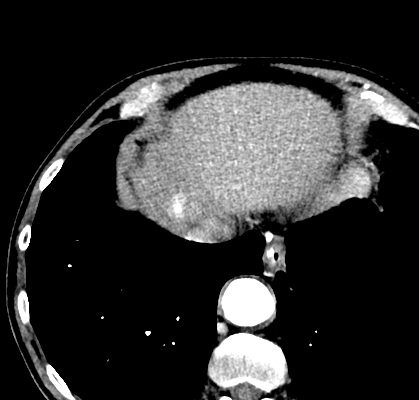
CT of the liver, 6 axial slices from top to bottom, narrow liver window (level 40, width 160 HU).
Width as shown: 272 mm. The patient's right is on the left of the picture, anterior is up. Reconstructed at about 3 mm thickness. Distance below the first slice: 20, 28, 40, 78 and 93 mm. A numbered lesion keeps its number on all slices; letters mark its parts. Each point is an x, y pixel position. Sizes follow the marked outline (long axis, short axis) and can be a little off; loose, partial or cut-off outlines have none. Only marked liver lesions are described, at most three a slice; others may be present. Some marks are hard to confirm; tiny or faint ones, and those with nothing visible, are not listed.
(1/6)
(1) There is a hyperattenuating lesion in the liver, measuring about 16 by 9 mm. It is hyperattenuating to the liver parenchyma by about 55 HU (110 versus 55 HU).
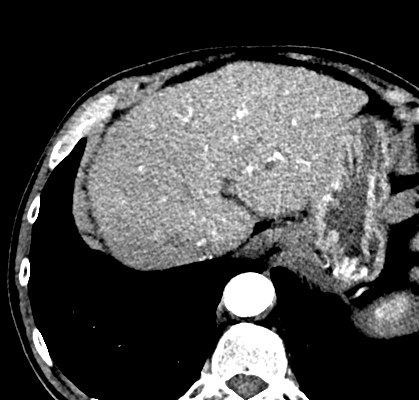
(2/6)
(2) There is a hypoattenuating focal lesion in the left lobe. It is larger on the slices below. Position: (269, 166).
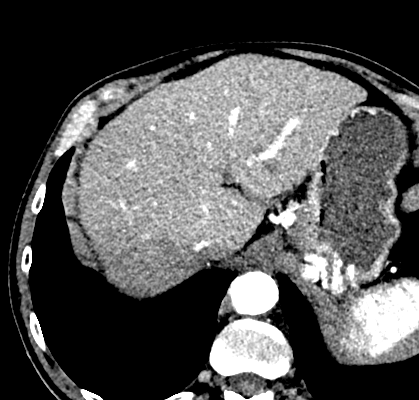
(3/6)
(2) This slice shows a hypoattenuating focal lesion in the left hepatic lobe, about 8 mm. Position: (270, 166).
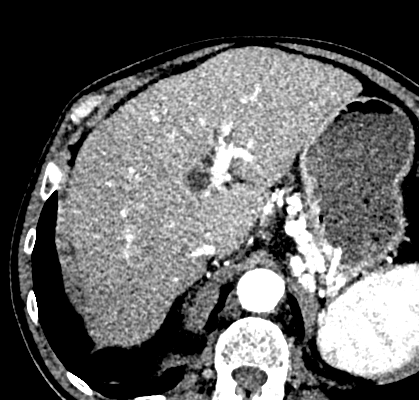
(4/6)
(3) There is a rounded hypoattenuating lesion in the liver, measuring about 16 by 15 mm. Its attenuation is about 10 HU; the adjacent liver is about 65 HU. Its margin is well defined.
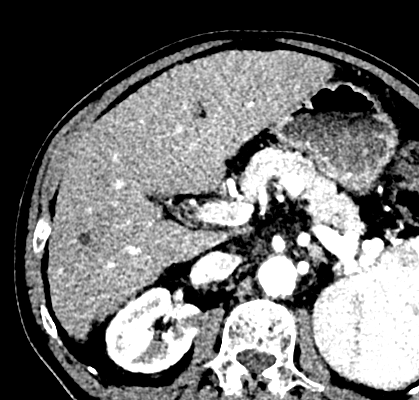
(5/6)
(4) A hypoattenuating lesion is seen in the right liver lobe; it measures about 8 mm on this slice. At this size it is too small to characterize. Position: (84, 239).
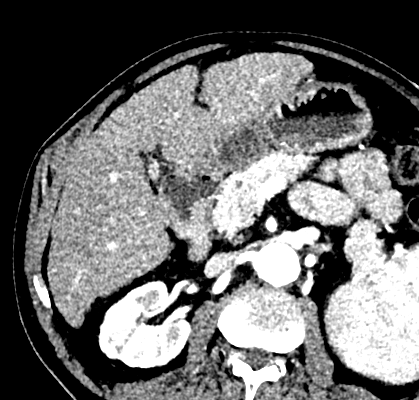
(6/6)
No liver lesion is outlined on this slice. The liver measures about 65 HU.
Conclusion: Four marked liver lesions are seen on these slices in both lobes. The largest spans 16 mm transverse, 15 mm anteroposterior and 18 mm craniocaudal, volume about 2.1 mL.